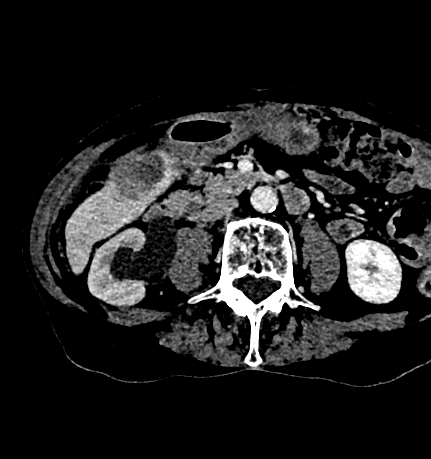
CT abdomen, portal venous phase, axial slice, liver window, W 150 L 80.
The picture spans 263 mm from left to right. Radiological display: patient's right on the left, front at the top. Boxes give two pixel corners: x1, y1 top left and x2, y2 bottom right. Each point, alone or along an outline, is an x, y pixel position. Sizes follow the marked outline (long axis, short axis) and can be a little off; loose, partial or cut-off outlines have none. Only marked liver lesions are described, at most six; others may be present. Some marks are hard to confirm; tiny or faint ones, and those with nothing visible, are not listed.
There is a hypoattenuating lesion mainly in the right lobe, abutting the liver capsule. It is larger on the slices above. Location on the image: (160, 165).